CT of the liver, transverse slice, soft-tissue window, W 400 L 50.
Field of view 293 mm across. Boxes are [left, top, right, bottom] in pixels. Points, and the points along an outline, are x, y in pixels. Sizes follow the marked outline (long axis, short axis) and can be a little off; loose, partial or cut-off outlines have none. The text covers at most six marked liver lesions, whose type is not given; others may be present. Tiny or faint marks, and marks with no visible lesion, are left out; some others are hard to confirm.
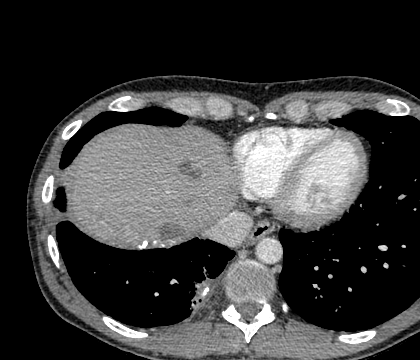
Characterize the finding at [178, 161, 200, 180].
Ovoid hypoattenuating lesion in the liver, about 17 x 10 mm. It is hypoattenuating to the liver parenchyma by about 55 HU (30 versus 85 HU). It is well defined.
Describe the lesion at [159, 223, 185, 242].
Oval hypoattenuating lesion in the right lobe, posteriorly, about 19 x 14 mm. It is hypoattenuating to the liver parenchyma by about 45 HU (35 versus 80 HU).